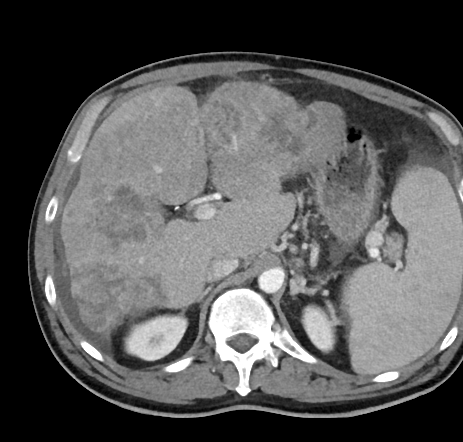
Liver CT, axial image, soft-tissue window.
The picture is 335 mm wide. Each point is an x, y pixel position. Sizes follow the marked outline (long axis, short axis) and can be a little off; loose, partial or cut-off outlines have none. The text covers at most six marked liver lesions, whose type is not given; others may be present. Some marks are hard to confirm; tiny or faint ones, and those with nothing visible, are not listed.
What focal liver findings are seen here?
This slice shows at least four marked areas, which belong to at least two liver lesions. (1a) Hypoattenuating part, 7.0 x 4.7 cm, in the right liver lobe, at (103, 294). (1b) Hypoattenuating part, in the right hepatic lobe, at (119, 215). (1c) Hypoattenuating part, 4.0 x 3.4 cm, in the left hepatic lobe, at (279, 135). (2) 3.2 x 2.8 cm round heterogeneous mass lesion in the left liver lobe, at (223, 119).
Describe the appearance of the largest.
Part 1a measures about 60 HU against about 85 HU in the liver around it.